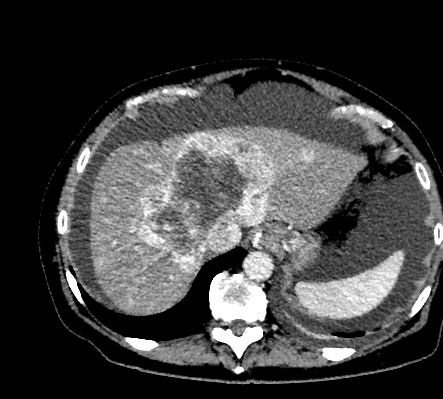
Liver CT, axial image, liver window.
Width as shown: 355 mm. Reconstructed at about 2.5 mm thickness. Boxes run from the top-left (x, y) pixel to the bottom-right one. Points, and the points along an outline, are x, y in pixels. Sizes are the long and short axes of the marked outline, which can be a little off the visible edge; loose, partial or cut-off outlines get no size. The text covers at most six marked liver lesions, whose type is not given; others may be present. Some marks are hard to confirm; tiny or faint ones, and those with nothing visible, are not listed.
{"findings": "Two marked liver lesions are seen on this slice. (1) Large heterogeneous mass lesion in the liver, at (215, 177). (2) 11 by 10 mm round hyperattenuating lesion in the left lobe, outline 304,149 309,149 312,151 313,157 311,160 305,161 302,159 301,152.", "appearance": "Lesion 1's attenuation is heterogeneous, from about 10 to 115 HU.", "impression": "Two liver lesions in both lobes on this slice."}